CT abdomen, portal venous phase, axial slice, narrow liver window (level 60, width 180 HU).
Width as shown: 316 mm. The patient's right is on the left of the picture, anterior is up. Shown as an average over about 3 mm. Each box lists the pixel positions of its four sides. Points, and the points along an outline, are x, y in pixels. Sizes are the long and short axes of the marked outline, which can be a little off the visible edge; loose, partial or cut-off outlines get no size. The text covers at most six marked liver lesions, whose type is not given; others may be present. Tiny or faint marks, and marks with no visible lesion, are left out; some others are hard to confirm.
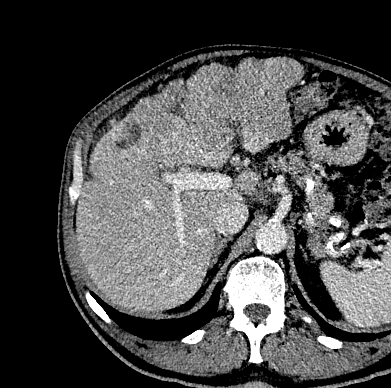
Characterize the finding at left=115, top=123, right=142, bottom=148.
Ovoid hypoattenuating, poorly enhancing lesion in the right liver lobe, about 26 x 18 mm. It is hypoattenuating to the liver parenchyma by about 35 HU (40 versus 75 HU).
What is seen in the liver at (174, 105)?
Hypoattenuating lesion in the liver. It is larger on the slices above. Its attenuation is about 50 HU; the adjacent liver is about 70 HU.